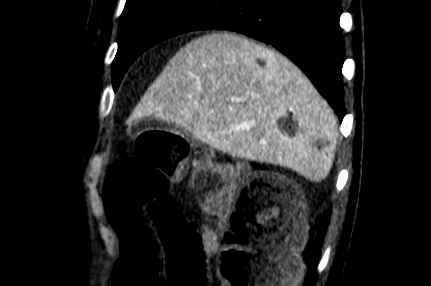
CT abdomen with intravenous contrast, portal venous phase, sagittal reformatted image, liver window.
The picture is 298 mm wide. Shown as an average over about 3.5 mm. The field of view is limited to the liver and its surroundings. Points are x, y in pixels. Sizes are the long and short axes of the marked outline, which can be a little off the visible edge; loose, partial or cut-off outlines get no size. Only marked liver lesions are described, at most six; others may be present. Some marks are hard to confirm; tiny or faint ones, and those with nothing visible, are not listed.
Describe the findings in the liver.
Three marked liver lesions are seen on this plane. (1) Hypoattenuating, poorly enhancing lesion, 18 x 14 mm, in the right hepatic lobe, toward the back, at (287, 124). (2) Hypoattenuating lesion, 8 x 6 mm, in the right liver lobe, at (261, 62). (3) Hypoattenuating lesion, in the right lobe, posteriorly, at (319, 144). Only its margin lies in this plane. At this size, lesion 2 is too small to characterize.
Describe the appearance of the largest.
Lesion 1's attenuation is about 60 HU; the adjacent liver is about 130 HU.